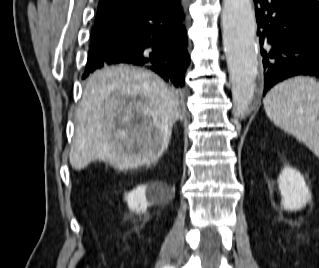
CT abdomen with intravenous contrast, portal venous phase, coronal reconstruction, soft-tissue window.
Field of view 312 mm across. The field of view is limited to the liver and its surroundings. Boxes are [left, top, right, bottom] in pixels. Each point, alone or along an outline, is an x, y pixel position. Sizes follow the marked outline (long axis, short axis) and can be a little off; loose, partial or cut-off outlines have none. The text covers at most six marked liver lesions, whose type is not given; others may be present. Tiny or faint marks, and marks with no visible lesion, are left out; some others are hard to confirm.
FINDINGS: A large hypoattenuating mass lesion is seen in the right lobe. It is hypoattenuating to the liver parenchyma by about 35 HU (65 versus 100 HU). It enhances only in part, measuring from about 30 to 105 HU. Location on the image: (128, 121).
Conclusion: Large hypoattenuating mass lesion in the right lobe on this plane.